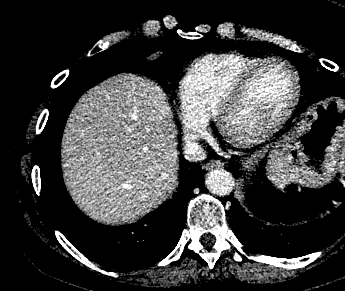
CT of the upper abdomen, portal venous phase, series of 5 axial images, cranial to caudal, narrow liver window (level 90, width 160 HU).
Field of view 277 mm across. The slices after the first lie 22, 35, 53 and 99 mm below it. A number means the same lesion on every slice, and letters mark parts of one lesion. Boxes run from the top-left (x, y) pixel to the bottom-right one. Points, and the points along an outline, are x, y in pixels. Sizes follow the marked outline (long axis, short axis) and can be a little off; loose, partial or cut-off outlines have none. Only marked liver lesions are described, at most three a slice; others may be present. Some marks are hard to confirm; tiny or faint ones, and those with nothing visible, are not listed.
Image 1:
No liver lesion is outlined on this slice.
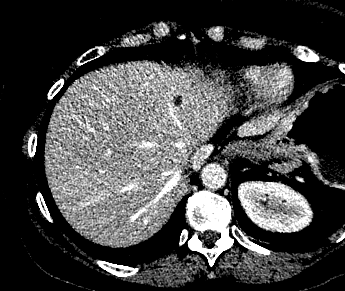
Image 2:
(1) This slice shows a hypoattenuating lesion in the liver, about 0.8 x 0.6 cm. It is too small to characterize. Its bounding box is (174, 96) to (181, 105).
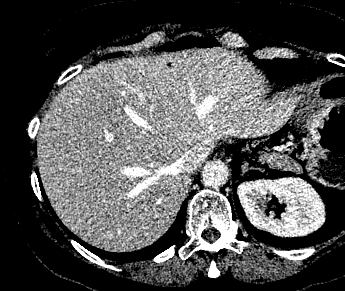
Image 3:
(2) There is a hypoattenuating lesion in the left liver lobe, measuring about 0.4 cm. It is too small to characterize. It lies within (166, 62) to (171, 66).
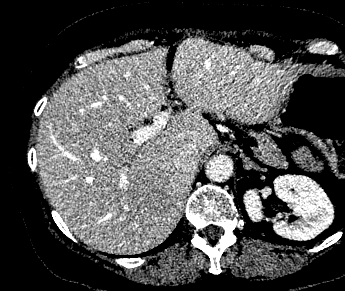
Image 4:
No focal liver lesion is marked on this slice.
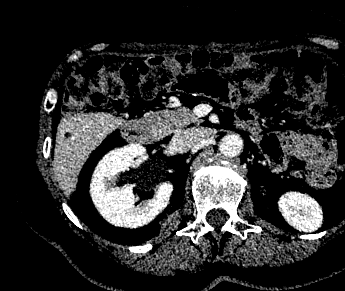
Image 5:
(3) This slice shows a hypoattenuating lesion in the right hepatic lobe, about 0.6 cm. It is too small to characterize. It lies within (64, 132) to (70, 138).
Conclusion: The scan holds three marked liver lesions in both lobes.